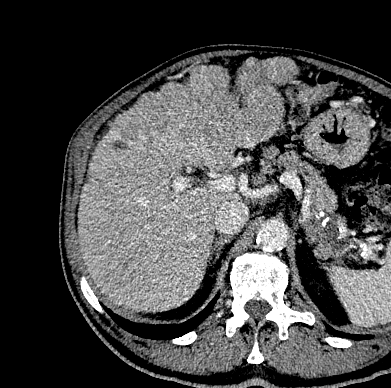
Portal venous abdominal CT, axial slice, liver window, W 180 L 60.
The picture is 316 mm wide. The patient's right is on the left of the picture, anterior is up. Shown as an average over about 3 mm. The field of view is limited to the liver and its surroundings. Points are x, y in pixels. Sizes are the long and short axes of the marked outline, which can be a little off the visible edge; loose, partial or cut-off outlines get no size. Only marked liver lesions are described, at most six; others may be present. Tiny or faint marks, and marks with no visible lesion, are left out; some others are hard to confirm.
- Findings: This slice shows two marked liver lesions. (1) Lesion, in the right hepatic lobe, at (128, 134). (2) Hypoattenuating focal lesion in the liver, at (165, 124).
- Impression: Two liver lesions on this slice.